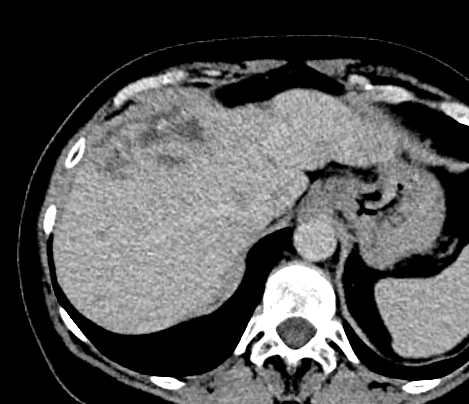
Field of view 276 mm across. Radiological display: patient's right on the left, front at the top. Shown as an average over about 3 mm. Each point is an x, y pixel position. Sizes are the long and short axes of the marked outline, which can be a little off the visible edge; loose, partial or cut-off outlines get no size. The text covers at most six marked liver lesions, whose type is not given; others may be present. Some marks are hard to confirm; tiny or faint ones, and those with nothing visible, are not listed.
Liver CT, axial image, liver window.
At least two marked liver lesions are seen on this slice. (1) Large hypoattenuating mass mainly in the right lobe, at (166, 135). It is larger on the slices below. (2) Hypoattenuating lesion, in the left hepatic lobe, subcapsular, at (265, 107). This slice passes near its upper end. Lesion 1 is hypoattenuating to the liver parenchyma by about 25 HU (50 versus 75 HU). Its attenuation is heterogeneous, from about 25 to 80 HU.